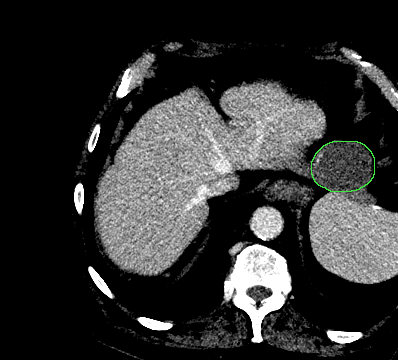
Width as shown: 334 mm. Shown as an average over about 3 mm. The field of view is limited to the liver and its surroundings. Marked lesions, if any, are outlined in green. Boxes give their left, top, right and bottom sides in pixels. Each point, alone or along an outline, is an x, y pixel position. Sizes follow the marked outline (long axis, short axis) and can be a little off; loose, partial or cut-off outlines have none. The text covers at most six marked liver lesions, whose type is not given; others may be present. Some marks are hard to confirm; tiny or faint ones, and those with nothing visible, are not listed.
CT abdomen, portal venous phase, axial image, liver window, W 180 L 90.
- Findings: A poorly enhancing, hypoattenuating mass is seen in the left hepatic lobe; it measures about 5.3 x 4.2 cm on this slice.
- Appearance: It is hypoattenuating to the liver parenchyma by about 60 HU (45 versus 105 HU).
- Impression: Poorly enhancing, hypoattenuating mass in the left hepatic lobe, up to 5.3 cm here.